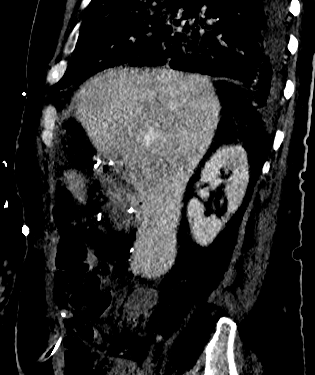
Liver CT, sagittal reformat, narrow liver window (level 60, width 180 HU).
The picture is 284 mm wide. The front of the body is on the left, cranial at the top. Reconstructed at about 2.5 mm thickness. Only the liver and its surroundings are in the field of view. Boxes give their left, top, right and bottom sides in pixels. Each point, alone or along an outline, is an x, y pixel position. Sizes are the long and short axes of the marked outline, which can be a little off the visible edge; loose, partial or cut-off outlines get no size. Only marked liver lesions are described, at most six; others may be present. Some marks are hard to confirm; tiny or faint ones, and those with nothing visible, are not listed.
FINDINGS: No focal liver lesion is marked on this plane.